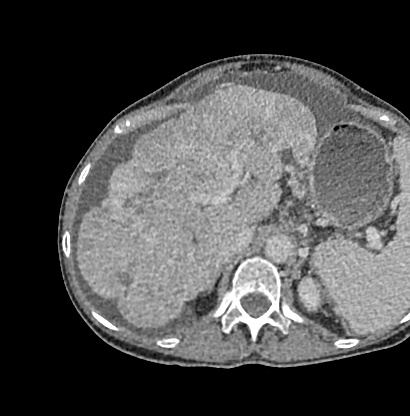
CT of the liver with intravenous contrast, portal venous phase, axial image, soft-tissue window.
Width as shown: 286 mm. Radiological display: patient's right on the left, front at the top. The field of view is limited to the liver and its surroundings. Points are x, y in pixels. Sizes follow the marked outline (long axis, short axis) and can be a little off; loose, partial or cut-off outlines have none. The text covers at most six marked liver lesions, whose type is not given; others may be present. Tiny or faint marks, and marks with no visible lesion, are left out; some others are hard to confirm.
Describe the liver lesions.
This slice shows at least three marked liver lesions. (1) Hypoattenuating lesion, mostly in the right hepatic lobe, at (140, 203). (2) Hypoattenuating, poorly enhancing lesion in the right lobe, posteriorly, at (124, 278). (3) Hypoattenuating lesion in the left lobe, at (237, 134).
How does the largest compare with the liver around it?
Lesion 1 is hypoattenuating to the liver parenchyma by about 25 HU (75 versus 100 HU). It enhances only in part, measuring from about 35 to 110 HU. It may consist of adjoining lesions.